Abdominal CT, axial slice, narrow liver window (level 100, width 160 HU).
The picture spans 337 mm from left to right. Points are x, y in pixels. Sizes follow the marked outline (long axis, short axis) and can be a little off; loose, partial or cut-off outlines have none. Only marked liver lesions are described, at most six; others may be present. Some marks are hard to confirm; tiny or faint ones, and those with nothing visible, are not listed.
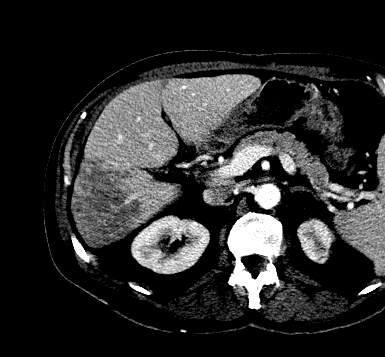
- Findings: There is a large hypoattenuating mass in the right hepatic lobe.
- Appearance: It measures about 75 HU against about 105 HU in the liver around it. It may consist of adjoining lesions.
- Position: It lies at (101, 189).
- Impression: Large hypoattenuating mass in the right hepatic lobe.